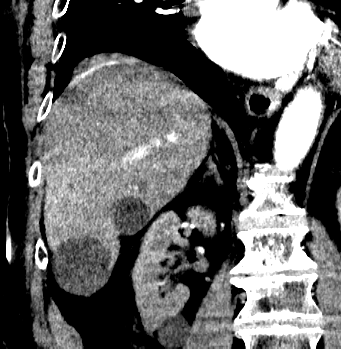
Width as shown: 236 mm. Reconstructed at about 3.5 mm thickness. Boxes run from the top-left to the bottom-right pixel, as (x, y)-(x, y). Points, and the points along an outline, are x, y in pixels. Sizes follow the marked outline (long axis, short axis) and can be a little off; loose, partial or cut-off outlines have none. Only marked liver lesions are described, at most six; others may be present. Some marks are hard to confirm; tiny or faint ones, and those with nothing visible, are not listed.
CT of the upper abdomen, coronal reformatted image, liver window.
{"findings": "This plane shows two marked areas that join into one lesion outside it. (1a) Round hypoattenuating part, 43 by 40 mm, in the right lobe, outline (69, 237) (90, 237) (95, 239) (97, 243) (104, 244) (107, 251) (113, 257) (113, 266) (109, 272) (109, 278) (103, 283) (103, 287) (94, 293) (70, 293) (57, 281) (55, 264) (53, 262) (54, 250) (68, 240). (1b) 27 by 26 mm hypoattenuating part in the right lobe, subcapsular, outline (123, 197) (139, 198) (147, 207) (147, 219) (140, 228) (133, 230) (132, 232) (121, 232) (116, 228) (113, 220) (113, 202).", "appearance": "Part 1a measures about 15 HU against about 55 HU in the liver around it."}